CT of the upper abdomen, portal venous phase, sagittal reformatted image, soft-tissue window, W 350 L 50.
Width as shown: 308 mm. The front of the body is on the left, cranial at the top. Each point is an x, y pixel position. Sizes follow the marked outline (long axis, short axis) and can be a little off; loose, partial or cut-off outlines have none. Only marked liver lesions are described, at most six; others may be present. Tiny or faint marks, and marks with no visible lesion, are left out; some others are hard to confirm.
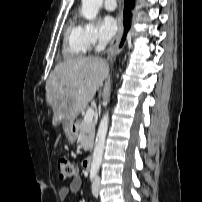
{"findings": "This plane shows a large lobulated hypoattenuating mass in the left liver lobe.", "appearance": "Its attenuation is about 70 HU; the adjacent liver is about 90 HU. It may consist of adjoining lesions.", "position": "(63, 104).", "impression": "Large lobulated hypoattenuating mass in the left liver lobe."}